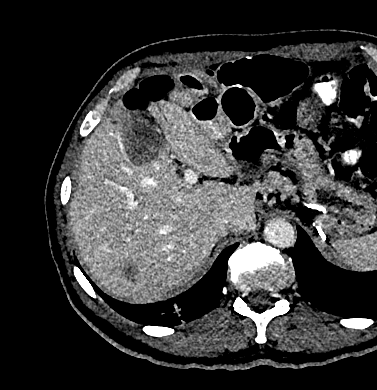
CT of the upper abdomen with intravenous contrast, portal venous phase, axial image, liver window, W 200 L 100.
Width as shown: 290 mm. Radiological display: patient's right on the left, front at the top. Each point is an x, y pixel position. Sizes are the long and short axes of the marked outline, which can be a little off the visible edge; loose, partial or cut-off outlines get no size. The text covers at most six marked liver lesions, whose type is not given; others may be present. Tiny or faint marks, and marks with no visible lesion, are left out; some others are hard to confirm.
Description: This slice shows two marked liver lesions. (1) Rounded hypoattenuating mass, 42 by 36 mm, mostly in the right hepatic lobe, at (144, 140). (2) Hypoattenuating focal lesion, 13 by 12 mm, in the right lobe, posteriorly, at (130, 271). Lesion 1 measures about 60 HU against about 115 HU in the liver around it.
Impression: Multiple liver lesions in the right lobe, up to 4.2 cm here.